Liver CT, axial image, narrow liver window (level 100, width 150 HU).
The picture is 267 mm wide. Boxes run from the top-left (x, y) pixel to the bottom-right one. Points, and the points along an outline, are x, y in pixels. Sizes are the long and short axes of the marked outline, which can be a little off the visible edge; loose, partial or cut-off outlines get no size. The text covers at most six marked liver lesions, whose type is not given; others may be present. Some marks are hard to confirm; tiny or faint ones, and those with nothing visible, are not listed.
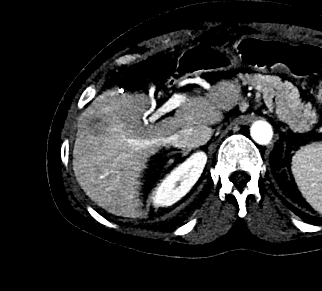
FINDINGS: A slightly hypoattenuating focal lesion is seen in the right liver lobe; it measures about 1.9 x 1.8 cm on this slice. It is hypoattenuating to the liver parenchyma by about 15 HU (90 versus 105 HU). Its outline runs through 94,114 99,114 103,116 106,121 106,126 103,132 98,135 92,134 84,125 85,119.
Conclusion: Slightly hypoattenuating focal lesion, 1.9 cm, in the right liver lobe.